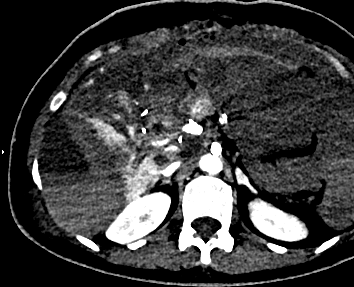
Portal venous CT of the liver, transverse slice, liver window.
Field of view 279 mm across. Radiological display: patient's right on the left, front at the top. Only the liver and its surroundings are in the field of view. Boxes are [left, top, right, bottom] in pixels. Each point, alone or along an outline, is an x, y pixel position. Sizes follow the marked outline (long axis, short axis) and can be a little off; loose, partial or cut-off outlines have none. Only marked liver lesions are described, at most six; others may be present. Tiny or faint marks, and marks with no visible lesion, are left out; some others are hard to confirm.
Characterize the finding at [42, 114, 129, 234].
Mass lesion in the right hepatic lobe, about 98 by 68 mm. It is partially enhancing, ranging from about 20 to 85 HU.
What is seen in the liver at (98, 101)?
Large mass lesion mostly in the right hepatic lobe.